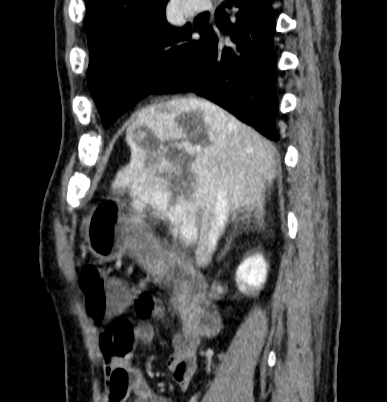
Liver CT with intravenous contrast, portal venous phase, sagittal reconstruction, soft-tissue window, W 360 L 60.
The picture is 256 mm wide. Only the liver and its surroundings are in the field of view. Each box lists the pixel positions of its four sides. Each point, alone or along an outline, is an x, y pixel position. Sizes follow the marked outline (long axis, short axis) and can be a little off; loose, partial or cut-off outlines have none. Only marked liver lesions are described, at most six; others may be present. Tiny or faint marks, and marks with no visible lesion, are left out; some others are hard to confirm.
FINDINGS: There is a large lobulated hypoattenuating mass lesion in the liver. It is hypoattenuating to the liver parenchyma by about 60 HU (80 versus 140 HU). It is partially enhancing, ranging from about 25 to 150 HU. It may consist of adjoining lesions. Location on the image: (170, 137).
Conclusion: Large lobulated hypoattenuating mass lesion in the liver on this plane.